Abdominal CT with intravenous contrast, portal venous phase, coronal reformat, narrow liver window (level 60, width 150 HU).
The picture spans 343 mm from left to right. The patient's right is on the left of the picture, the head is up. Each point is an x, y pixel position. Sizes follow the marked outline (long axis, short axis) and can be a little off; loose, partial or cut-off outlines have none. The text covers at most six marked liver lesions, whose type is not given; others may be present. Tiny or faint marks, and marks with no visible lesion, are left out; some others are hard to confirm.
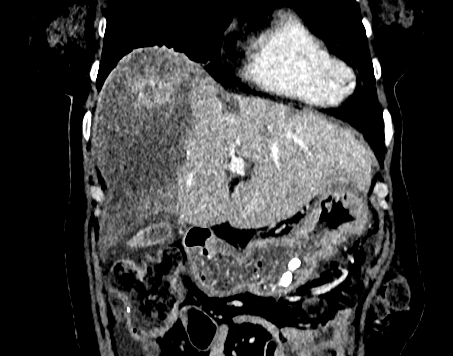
FINDINGS: This plane shows two marked areas that join into one lesion outside it. (1a) Large poorly enhancing, hypoattenuating part in the liver, subcapsular, at (139, 144). (1b) Oval poorly enhancing, hypoattenuating part, 21 by 13 mm, in the left liver lobe, at (229, 102). Part 1a's attenuation is about 40 HU; the adjacent liver is about 75 HU.